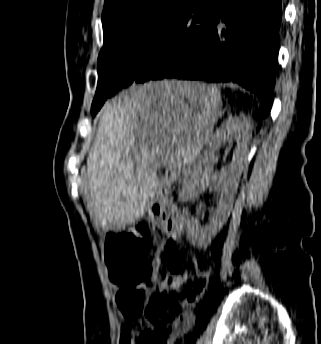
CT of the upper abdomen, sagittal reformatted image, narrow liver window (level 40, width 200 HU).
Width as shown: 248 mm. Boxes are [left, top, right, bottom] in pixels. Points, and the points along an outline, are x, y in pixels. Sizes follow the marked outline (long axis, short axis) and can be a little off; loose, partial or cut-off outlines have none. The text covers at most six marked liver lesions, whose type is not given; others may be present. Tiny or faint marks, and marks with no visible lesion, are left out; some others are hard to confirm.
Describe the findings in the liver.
Lesion mainly in the right lobe, about 68 x 54 mm.
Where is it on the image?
Its bounding box is [130, 85, 205, 170].